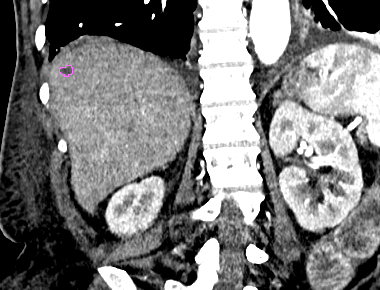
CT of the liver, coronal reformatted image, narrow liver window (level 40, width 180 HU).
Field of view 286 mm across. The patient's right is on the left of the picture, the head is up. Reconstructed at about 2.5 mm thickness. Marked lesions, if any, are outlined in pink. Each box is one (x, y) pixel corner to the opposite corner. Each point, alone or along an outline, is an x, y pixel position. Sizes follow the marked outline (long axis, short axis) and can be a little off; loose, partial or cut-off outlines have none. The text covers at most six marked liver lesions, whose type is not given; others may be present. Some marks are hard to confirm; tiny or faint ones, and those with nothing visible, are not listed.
Description: There is a hypoattenuating focal lesion in the right hepatic lobe, measuring about 9 x 6 mm.
Conclusion: Hypoattenuating focal lesion in the right hepatic lobe, 9 mm on this plane.